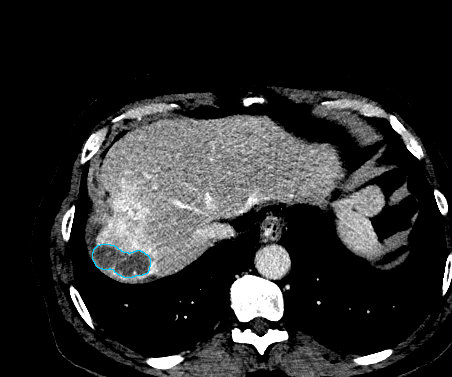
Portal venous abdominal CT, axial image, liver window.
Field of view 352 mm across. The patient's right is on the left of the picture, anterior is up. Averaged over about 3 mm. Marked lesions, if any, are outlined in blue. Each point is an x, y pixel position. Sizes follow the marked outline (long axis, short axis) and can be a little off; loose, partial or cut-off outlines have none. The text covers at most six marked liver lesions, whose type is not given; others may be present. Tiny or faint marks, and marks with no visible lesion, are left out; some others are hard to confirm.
Findings: This slice shows a hypoattenuating, poorly enhancing lesion in the right liver lobe, posteriorly, about 45 x 20 mm. It measures about 55 HU against about 120 HU in the liver around it.
Summary: Hypoattenuating, poorly enhancing lesion, 4.5 cm, in the right liver lobe.